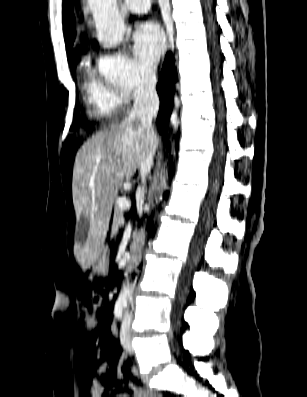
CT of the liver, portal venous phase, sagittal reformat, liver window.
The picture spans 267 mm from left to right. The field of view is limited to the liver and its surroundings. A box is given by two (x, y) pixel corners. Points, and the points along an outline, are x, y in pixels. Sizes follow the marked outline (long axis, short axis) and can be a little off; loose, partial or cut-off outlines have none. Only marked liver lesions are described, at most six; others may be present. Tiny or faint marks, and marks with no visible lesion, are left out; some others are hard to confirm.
Findings: This plane shows two marked liver lesions. (1) Hypoattenuating, poorly enhancing lesion, 26 by 13 mm, mostly in the left hepatic lobe, subcapsular, outline (79, 217) (88, 217) (89, 221) (88, 237) (86, 238) (86, 241) (84, 242) (84, 244) (77, 244) (74, 237) (74, 231) (77, 221) (79, 220). (2) Hypoattenuating focal lesion in the liver, at (135, 122). Lesion 1 is hypoattenuating to the liver parenchyma by about 55 HU (50 versus 105 HU). It is well defined.
IMPRESSION: Two liver lesions, the largest 2.6 cm on this plane.